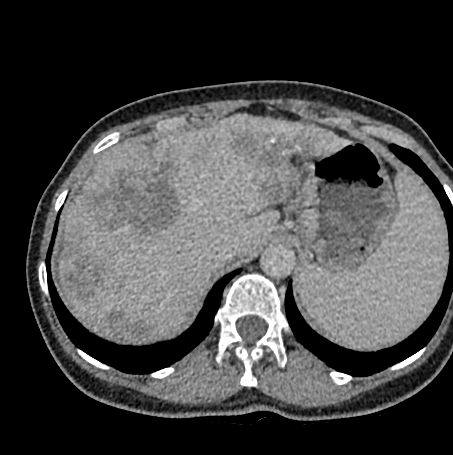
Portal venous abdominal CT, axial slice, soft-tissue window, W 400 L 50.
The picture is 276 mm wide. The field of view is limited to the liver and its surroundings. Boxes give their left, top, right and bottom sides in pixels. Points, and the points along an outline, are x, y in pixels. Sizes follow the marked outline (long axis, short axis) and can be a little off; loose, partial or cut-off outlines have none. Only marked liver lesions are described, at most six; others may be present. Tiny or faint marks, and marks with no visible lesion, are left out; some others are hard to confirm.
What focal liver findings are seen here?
This slice shows five marked areas, which belong to four liver lesions. (1a) 64 by 48 mm hypoattenuating part mostly in the right hepatic lobe, outline (155, 146) (171, 149) (179, 162) (178, 171) (172, 181) (179, 202) (179, 215) (174, 224) (153, 235) (103, 228) (86, 205) (85, 195) (88, 192) (99, 191) (106, 187) (116, 171) (120, 169) (137, 170) (144, 168) (149, 161) (151, 149). (2) Lobulated hypoattenuating lesion, mainly in the left lobe, at (273, 186). (1b) Hypoattenuating part, 38 by 32 mm, in the right lobe, outline (61, 246) (67, 246) (83, 253) (93, 255) (106, 262) (109, 269) (108, 280) (91, 300) (81, 301) (67, 295) (63, 291) (62, 280) (68, 270) (69, 262) (60, 253). (3) Oval poorly enhancing, hypoattenuating lesion, 14 by 11 mm, in the right hepatic lobe, outline (112, 310) (121, 311) (126, 323) (116, 326) (106, 324) (104, 322) (104, 317). (4) Ovoid poorly enhancing, hypoattenuating focal lesion, 12 by 7 mm, in the right lobe, outline (139, 321) (144, 322) (149, 326) (150, 330) (148, 333) (141, 333) (132, 327) (132, 324).
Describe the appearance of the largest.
Part 1a measures about 50 HU against about 90 HU in the liver around it. It is partially enhancing, ranging from about 20 to 90 HU.